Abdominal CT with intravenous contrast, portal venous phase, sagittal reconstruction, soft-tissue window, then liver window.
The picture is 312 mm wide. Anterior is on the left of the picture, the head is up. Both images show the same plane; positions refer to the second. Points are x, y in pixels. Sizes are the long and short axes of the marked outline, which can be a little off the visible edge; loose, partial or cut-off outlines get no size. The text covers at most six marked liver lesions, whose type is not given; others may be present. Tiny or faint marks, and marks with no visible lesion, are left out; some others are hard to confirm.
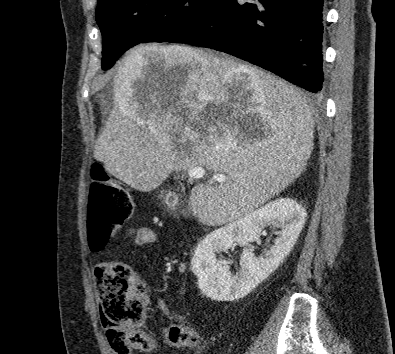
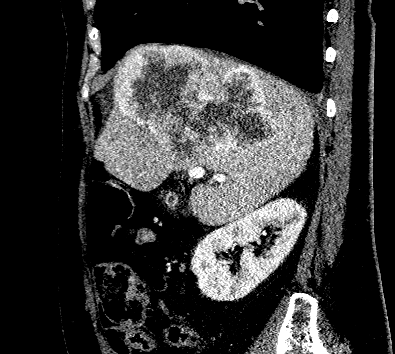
Description: This plane shows a large mass lesion with heterogeneous enhancement in the liver. It enhances only in part, measuring from about 15 to 125 HU. It could be a cluster of lesions or two adjacent lesions that have merged. It lies at (167, 85).
Conclusion: Large mass lesion with heterogeneous enhancement in the liver.